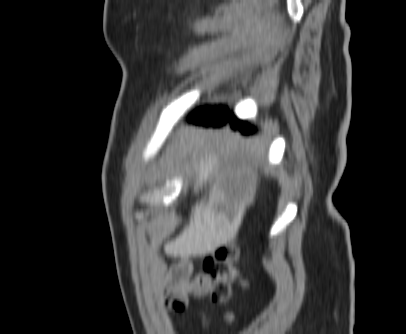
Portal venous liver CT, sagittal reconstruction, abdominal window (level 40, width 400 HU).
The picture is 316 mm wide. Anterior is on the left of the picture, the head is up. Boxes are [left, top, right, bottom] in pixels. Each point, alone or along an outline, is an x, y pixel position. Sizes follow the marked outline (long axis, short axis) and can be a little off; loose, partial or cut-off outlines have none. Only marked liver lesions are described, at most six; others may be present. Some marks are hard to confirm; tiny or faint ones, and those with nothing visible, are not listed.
FINDINGS: Large lobulated poorly enhancing, hypoattenuating mass in the right liver lobe. It measures about 40 HU against about 80 HU in the liver around it. It could be a cluster of lesions or two adjacent lesions that have merged. Position: (235, 167).
Summary: Large lobulated poorly enhancing, hypoattenuating mass in the right liver lobe.